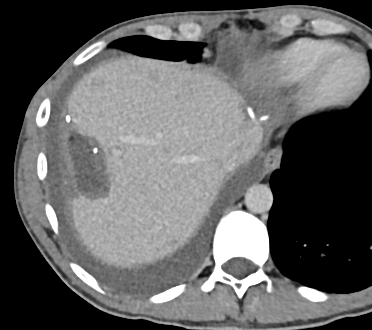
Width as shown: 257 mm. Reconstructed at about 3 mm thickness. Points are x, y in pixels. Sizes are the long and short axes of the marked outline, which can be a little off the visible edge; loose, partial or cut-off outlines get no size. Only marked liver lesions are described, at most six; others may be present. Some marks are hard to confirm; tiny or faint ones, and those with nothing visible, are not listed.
Portal venous abdominal CT, axial image, abdominal window (level 50, width 350 HU).
A hypoattenuating lesion is seen in the right lobe, toward the back; it measures about 4 mm on this slice. At this size it is too small to characterize. Position: (174, 242).